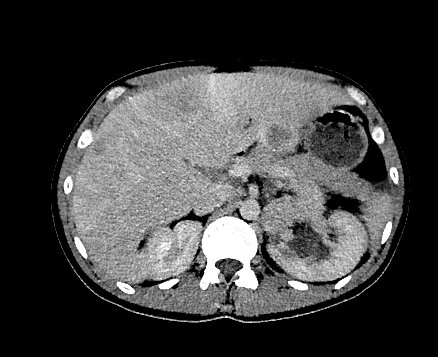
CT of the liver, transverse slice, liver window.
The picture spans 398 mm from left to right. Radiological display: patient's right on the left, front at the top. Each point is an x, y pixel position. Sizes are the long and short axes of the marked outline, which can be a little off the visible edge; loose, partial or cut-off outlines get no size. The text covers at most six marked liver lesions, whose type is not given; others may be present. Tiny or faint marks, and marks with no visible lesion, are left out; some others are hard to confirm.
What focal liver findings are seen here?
A round faintly hypoattenuating lesion is seen in the left lobe; it measures about 2.3 x 2.2 cm on this slice.
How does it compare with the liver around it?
It is hypoattenuating to the liver parenchyma by about 15 HU (55 versus 70 HU).